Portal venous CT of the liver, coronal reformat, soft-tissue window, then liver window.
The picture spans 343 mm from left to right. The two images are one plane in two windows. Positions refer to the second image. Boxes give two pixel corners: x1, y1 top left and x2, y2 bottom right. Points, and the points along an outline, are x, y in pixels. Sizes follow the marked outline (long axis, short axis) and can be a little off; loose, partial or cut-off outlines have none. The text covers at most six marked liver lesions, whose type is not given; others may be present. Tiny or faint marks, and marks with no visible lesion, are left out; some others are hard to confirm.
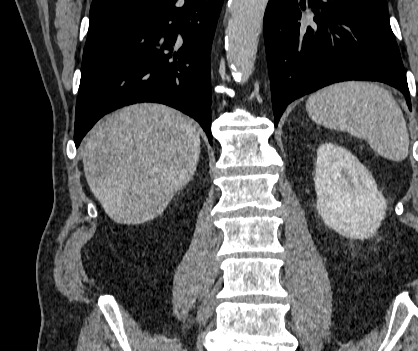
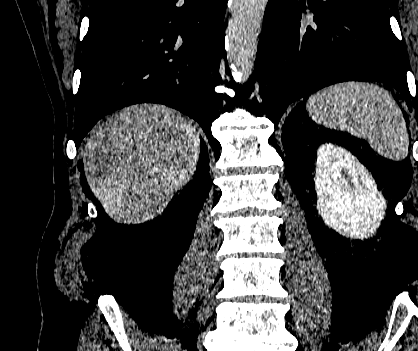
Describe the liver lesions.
Slightly hypoattenuating lesion in the right hepatic lobe.
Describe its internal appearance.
It measures about 75 HU against about 90 HU in the liver around it.
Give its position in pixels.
Location on the image: (140, 203).